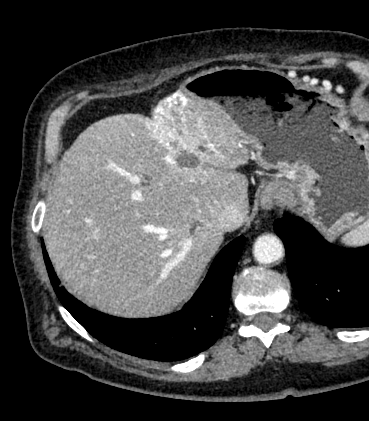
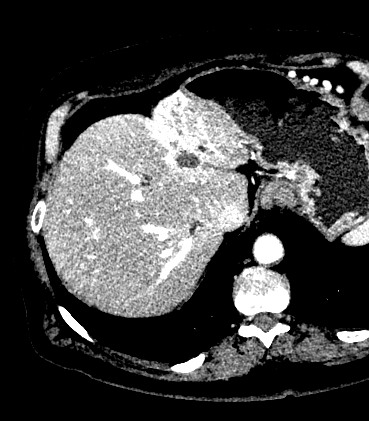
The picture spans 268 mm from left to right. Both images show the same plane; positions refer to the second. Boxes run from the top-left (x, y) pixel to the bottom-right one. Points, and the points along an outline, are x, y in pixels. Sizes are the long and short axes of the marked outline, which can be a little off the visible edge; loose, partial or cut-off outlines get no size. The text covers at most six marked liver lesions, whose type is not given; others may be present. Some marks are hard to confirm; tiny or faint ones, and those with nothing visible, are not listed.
CT abdomen, axial image, shown in an abdominal window and a narrow liver window.
On this image: There is a hypoattenuating lesion in the liver, measuring about 16 x 11 mm. It is well circumscribed. Outline: 182,152 194,155 197,158 197,164 195,166 179,165 177,158.
Summary: Hypoattenuating lesion in the liver, up to 1.6 cm here.